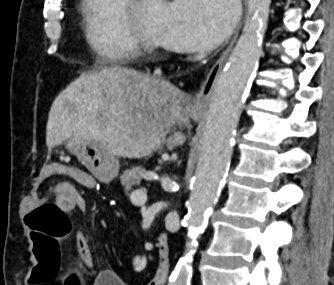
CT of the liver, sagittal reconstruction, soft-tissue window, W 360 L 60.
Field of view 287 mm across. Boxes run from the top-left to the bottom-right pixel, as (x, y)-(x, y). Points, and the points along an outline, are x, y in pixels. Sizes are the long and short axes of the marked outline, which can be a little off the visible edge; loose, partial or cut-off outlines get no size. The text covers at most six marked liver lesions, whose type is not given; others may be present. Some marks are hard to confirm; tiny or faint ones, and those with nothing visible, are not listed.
- Findings: This plane shows three marked liver lesions. (1) Large hypoattenuating mass in the left liver lobe, at (144, 105). (2) Hypoattenuating lesion, 13 x 11 mm, in the left hepatic lobe, within (63, 100)-(76, 113). (3) Hypoattenuating lesion, in the left lobe, at (81, 89). Only its margin lies in this plane.
- Appearance: Lesion 1 measures about 80 HU against about 105 HU in the liver around it.
- Impression: Three liver lesions in the left lobe on this plane. All are hypoattenuating to the liver.